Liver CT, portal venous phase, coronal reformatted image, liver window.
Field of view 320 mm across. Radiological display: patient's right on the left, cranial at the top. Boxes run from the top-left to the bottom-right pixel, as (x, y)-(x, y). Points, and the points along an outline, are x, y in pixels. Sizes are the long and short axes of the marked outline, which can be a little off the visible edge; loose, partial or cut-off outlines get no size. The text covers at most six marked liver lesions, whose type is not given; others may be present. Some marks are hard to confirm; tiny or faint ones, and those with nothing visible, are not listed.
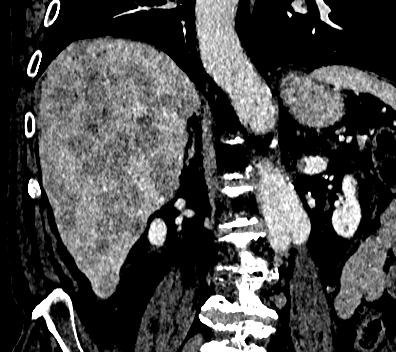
Findings: This plane shows at least two marked liver lesions. (1) Large hypoattenuating mass in the right hepatic lobe, at (103, 154). (2) Hypoattenuating focal lesion, 19 x 15 mm, in the right liver lobe, subcapsular, within (97, 273)-(116, 295). Lesion 1 measures about 70 HU against about 95 HU in the liver around it. It may consist of adjoining lesions.
Summary: Multiple liver lesions in the right lobe.